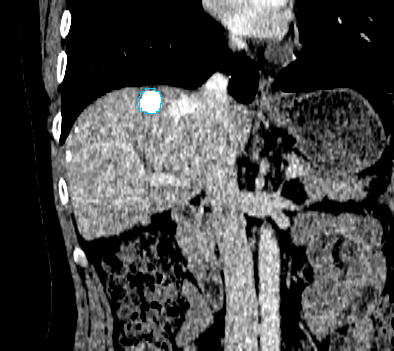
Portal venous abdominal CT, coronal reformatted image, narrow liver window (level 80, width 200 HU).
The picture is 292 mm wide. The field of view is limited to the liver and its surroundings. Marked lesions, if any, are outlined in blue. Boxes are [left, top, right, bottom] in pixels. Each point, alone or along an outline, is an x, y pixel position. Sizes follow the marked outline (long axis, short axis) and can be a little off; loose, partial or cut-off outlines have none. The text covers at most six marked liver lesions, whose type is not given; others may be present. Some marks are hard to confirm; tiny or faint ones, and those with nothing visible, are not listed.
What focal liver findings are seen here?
This plane shows a rounded markedly hyperattenuating focal lesion in the right hepatic lobe, about 18 by 16 mm.
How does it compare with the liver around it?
A markedly hyperattenuating focus of over 500 HU lies within it at (148, 95).